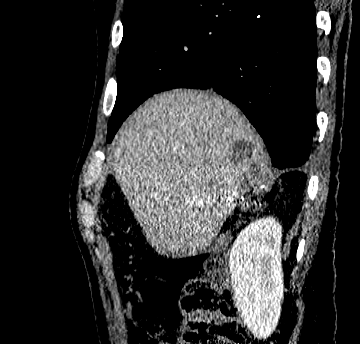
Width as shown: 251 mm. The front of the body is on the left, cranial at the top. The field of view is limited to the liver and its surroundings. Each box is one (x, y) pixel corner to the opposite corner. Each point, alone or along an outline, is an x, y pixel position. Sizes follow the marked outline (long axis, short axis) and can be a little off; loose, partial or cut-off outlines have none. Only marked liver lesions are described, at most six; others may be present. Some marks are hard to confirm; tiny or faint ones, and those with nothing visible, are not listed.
Liver CT, sagittal reformatted image, narrow liver window (level 70, width 200 HU).
- Findings: This plane shows two marked areas that join into one lesion outside it. (1a) 1.8 x 1.6 cm rounded hypoattenuating part in the right hepatic lobe, posteriorly, within (231, 139) to (253, 162). (1b) 1.2 x 0.9 cm ovoid hypoattenuating part in the right liver lobe, posteriorly, within (247, 163) to (260, 178).
- Appearance: Part 1a is hypoattenuating to the liver parenchyma by about 40 HU (45 versus 85 HU).